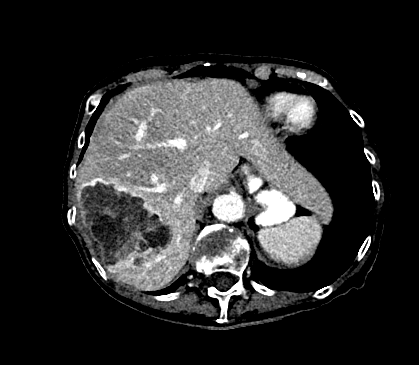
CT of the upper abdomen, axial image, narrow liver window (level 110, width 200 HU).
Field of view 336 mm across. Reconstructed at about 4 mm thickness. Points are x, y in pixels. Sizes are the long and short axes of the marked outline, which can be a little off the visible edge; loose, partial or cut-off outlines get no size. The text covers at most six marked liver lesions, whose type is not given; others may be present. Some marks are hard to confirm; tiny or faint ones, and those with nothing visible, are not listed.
Description: There is a hypoattenuating mass lesion in the right lobe, measuring about 81 x 59 mm. It is hypoattenuating to the liver parenchyma by about 80 HU (55 versus 135 HU). Its attenuation is heterogeneous, from about 25 to 105 HU. It is well defined.
Impression: Hypoattenuating mass lesion in the right lobe, up to 8.1 cm here.